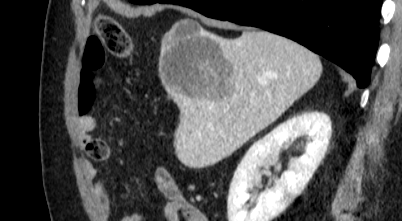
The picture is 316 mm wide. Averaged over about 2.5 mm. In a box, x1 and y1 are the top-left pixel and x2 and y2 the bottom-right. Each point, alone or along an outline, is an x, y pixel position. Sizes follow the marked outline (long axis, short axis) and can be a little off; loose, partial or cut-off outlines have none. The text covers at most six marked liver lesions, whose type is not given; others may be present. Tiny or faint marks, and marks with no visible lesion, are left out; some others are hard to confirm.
CT abdomen, portal venous phase, sagittal reformatted image, abdominal window (level 50, width 400 HU).
- Findings: An oval hypoattenuating lesion is seen mainly in the right lobe, subcapsular; it measures about 7.0 x 5.2 cm on this plane.
- Appearance: Its attenuation is about 50 HU; the adjacent liver is about 130 HU. It is partially enhancing, ranging from about 25 to 90 HU.
- Position: It lies within x1=162 y1=22 x2=232 y2=101.
- Impression: Oval hypoattenuating lesion mainly in the right lobe, 7.0 cm on this plane.